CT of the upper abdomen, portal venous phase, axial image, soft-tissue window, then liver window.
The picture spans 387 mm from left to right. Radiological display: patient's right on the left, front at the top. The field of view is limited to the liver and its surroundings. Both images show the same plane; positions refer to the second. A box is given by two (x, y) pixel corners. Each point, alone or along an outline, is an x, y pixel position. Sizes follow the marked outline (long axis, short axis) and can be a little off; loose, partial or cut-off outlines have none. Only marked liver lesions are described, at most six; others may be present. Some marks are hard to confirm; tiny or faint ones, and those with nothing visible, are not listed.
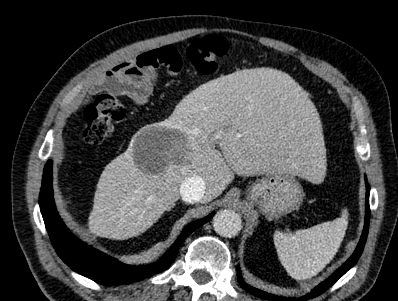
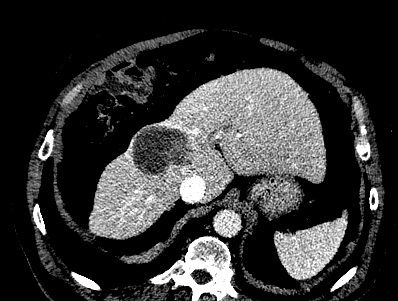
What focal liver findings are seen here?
This slice shows a poorly enhancing, hypoattenuating mass in the liver, about 6.0 x 4.8 cm.
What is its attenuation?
It measures about 40 HU against about 110 HU in the liver around it.
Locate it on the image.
It lies within (132, 127)-(191, 174).